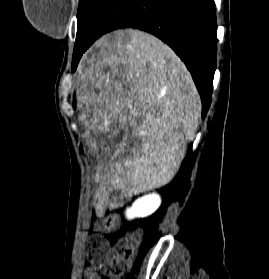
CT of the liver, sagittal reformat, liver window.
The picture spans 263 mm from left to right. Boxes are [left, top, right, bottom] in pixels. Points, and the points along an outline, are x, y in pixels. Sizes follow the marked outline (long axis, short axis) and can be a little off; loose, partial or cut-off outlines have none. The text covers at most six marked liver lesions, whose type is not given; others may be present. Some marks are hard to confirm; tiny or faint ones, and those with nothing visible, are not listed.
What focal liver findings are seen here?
This plane shows at least four marked areas, which belong to at least two liver lesions. (1a) Large hypoattenuating part, in the right lobe, at (105, 92). (2) Round hypoattenuating lesion, 1.5 x 1.4 cm, in the right lobe, within [109, 188, 123, 202]. (1b) Hypoattenuating part in the right lobe, at (155, 111). (1c) Hypoattenuating part, 0.9 x 0.7 cm, in the right liver lobe, toward the back, within [175, 125, 182, 132].
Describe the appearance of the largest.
Part 1a's attenuation is about 80 HU; the adjacent liver is about 100 HU. It may consist of adjoining lesions.